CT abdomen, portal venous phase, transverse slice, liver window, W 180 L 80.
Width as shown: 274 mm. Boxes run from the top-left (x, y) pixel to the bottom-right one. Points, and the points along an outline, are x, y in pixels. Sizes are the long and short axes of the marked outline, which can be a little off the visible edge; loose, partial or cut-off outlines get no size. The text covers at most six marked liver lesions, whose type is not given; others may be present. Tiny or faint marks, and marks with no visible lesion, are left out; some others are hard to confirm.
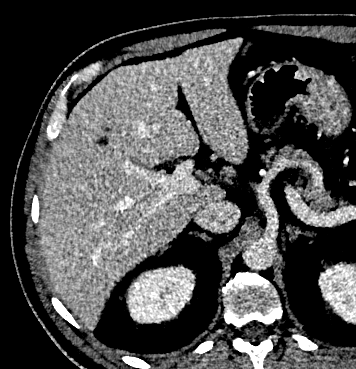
- Findings: There is a hypoattenuating lesion in the right liver lobe, measuring about 9 mm. It is too small to characterize.
- Position: 102,136 107,138 107,143 105,145 100,145 97,143 97,140.
- Impression: Hypoattenuating lesion in the right liver lobe, 9 mm on this slice.